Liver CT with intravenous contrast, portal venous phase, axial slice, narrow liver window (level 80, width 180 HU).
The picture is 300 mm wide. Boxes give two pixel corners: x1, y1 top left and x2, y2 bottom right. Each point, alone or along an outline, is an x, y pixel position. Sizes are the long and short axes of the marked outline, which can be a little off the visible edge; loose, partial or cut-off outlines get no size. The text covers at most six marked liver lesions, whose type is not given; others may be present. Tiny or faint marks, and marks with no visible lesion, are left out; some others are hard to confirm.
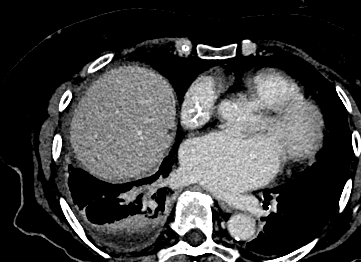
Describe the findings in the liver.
This slice shows a hypoattenuating lesion in the liver, about 4 mm. It is too small to characterize.
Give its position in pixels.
Position: x1=168 y1=129 x2=172 y2=133.